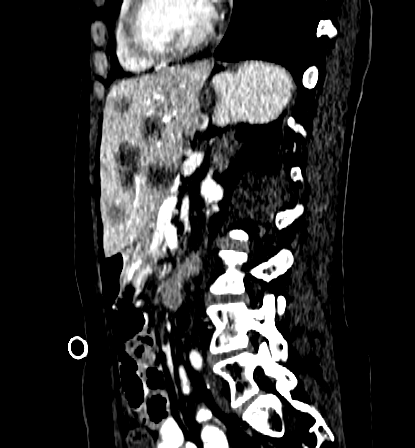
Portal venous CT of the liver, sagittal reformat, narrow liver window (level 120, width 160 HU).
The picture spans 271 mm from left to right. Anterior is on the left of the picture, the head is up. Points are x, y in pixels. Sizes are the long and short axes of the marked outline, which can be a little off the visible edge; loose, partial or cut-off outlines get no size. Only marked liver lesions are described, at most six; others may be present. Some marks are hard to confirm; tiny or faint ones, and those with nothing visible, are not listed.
- Findings: There are four marked areas on this plane; they are parts of two liver lesions. (1a) Lobulated hypoattenuating part, mostly in the left hepatic lobe, at (159, 175). (2) Hypoattenuating lesion, 19 by 16 mm, in the left liver lobe, at (152, 129). (1b) Ovoid hypoattenuating part, 14 by 10 mm, in the left lobe, at (113, 212). (1c) 12 by 10 mm rounded hypoattenuating part in the left lobe, at (121, 105).
- Appearance: Part 1a is hypoattenuating to the liver parenchyma by about 65 HU (85 versus 150 HU). It shows heterogeneous contrast enhancement, from about 55 to 145 HU. Its outline is notched, as when neighboring lesions touch.
- Impression: Multiple liver lesions in the left lobe. All are hypoattenuating to the liver.